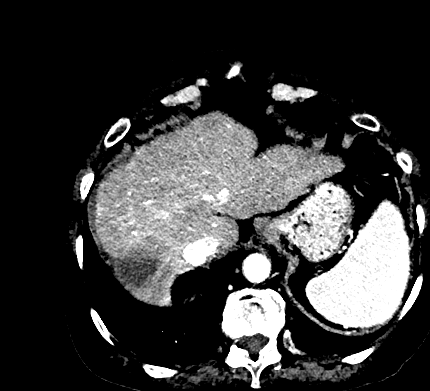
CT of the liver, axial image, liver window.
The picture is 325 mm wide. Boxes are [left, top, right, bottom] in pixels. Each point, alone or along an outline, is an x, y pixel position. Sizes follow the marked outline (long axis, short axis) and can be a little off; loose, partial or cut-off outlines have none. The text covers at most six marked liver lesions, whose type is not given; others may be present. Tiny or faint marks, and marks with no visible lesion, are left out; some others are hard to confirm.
- Findings: This slice shows a hypoattenuating lesion in the right lobe.
- Appearance: It is hypoattenuating to the liver parenchyma by about 40 HU (25 versus 65 HU).
- Position: (135, 270).
- Impression: Hypoattenuating lesion in the right lobe.